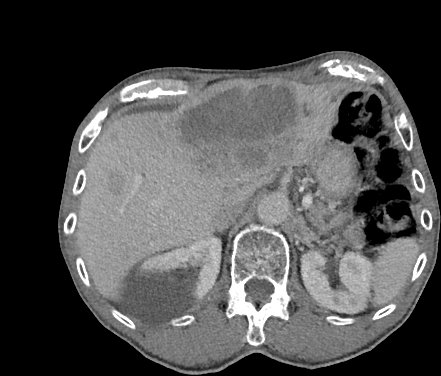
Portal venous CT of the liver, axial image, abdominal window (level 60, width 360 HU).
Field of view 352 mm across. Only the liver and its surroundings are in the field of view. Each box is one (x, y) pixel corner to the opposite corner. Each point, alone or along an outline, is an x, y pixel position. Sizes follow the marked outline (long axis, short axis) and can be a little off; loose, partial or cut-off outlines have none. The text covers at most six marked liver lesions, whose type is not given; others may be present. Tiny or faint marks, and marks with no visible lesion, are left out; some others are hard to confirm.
On this image: This slice shows at least three marked liver lesions. (1) 100 by 71 mm poorly enhancing, hypoattenuating lesion mainly in the left lobe, outline 260,84 273,87 285,86 294,95 297,106 296,121 280,137 288,145 287,154 282,156 277,152 272,152 265,165 246,170 232,180 200,174 191,161 190,151 179,139 177,124 183,112 232,87 238,87 247,92. (2) 19 by 14 mm oval hypoattenuating lesion in the right hepatic lobe, outline 113,172 121,174 124,178 124,186 119,194 112,193 108,188 108,176 110,173. (3) Hypoattenuating lesion in the left hepatic lobe, at (316, 153). This slice passes near its lower end. Lesion 1's attenuation is about 45 HU; the adjacent liver is about 85 HU.
Summary: Multiple liver lesions in both lobes, up to 10.0 cm here. All are hypoattenuating to the liver.